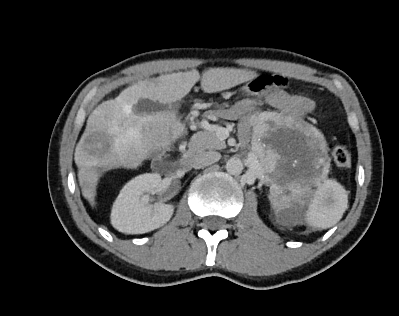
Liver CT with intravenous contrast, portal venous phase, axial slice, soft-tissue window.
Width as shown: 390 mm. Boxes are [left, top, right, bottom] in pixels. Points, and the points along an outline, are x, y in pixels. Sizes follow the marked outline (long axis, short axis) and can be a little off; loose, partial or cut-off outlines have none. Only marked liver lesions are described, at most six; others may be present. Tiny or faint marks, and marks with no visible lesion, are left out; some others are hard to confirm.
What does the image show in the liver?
This slice shows a rounded poorly enhancing, hypoattenuating mass in the right hepatic lobe, about 3.4 x 2.9 cm.
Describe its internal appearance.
It is hypoattenuating to the liver parenchyma by about 35 HU (55 versus 90 HU).
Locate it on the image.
Its edge follows 95,129 103,129 110,134 113,138 113,144 110,153 101,158 91,155 87,155 83,153 80,148 84,135 88,131.